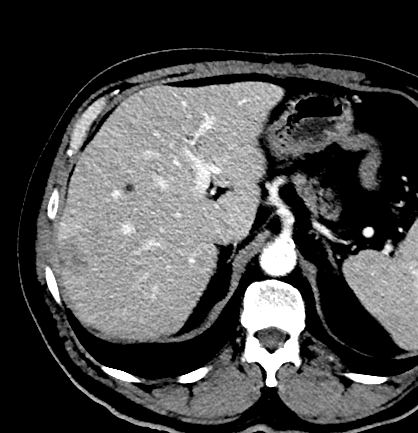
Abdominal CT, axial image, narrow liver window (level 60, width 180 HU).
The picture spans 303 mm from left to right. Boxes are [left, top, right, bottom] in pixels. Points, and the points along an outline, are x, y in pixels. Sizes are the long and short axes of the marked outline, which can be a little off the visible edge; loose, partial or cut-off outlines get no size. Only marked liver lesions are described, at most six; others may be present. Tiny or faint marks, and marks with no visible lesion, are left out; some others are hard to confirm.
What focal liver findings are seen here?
This slice shows two marked liver lesions. (1) Mildly hypoattenuating lesion in the right liver lobe, at (73, 256). This slice passes near its upper end. (2) Hypoattenuating focal lesion, 7 mm, in the right hepatic lobe, within [125, 184, 133, 191]. At this size, lesion 2 is too small to characterize.
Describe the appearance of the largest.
Lesion 1's attenuation is about 70 HU; the adjacent liver is about 85 HU.